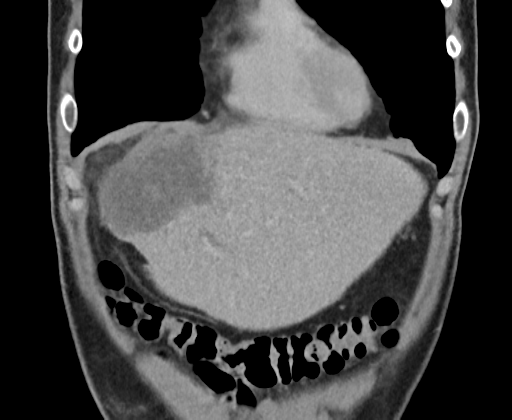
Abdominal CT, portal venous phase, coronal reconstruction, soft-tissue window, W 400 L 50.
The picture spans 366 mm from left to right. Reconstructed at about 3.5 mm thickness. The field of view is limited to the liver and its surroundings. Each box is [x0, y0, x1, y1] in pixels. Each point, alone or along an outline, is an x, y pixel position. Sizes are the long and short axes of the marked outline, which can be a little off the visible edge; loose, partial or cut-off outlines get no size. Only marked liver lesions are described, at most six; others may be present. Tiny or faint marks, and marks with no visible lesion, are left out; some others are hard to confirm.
Hypoattenuating, poorly enhancing mass lesion in the liver, subcapsular, about 8.9 x 6.3 cm. It is hypoattenuating to the liver parenchyma by about 50 HU (40 versus 90 HU). Its bounding box is [100, 130, 213, 235].